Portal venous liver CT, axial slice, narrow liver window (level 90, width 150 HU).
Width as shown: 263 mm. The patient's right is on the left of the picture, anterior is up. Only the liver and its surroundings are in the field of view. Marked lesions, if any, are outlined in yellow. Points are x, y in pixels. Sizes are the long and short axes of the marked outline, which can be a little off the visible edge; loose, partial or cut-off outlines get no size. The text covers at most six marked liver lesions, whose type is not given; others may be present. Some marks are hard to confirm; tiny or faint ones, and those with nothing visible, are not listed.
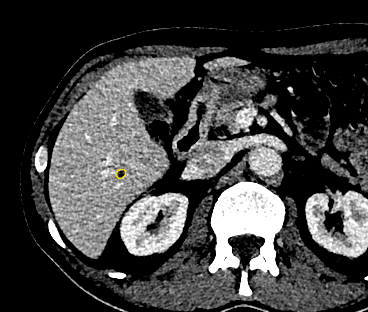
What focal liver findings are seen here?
There is a hypoattenuating focal lesion in the right hepatic lobe, measuring about 0.6 cm. It is too small to characterize.